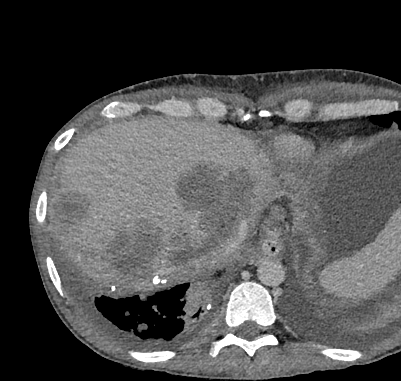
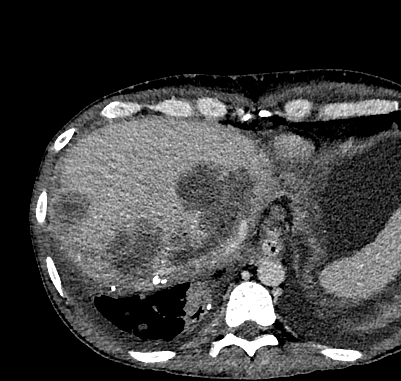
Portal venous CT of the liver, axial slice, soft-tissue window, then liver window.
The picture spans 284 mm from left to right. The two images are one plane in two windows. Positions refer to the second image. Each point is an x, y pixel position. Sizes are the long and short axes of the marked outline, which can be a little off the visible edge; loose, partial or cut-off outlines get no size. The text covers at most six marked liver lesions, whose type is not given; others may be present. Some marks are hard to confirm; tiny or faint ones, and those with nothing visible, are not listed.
This slice shows two marked liver lesions. (1) Hypoattenuating, poorly enhancing mass lesion, 133 by 57 mm overall, in the liver, at (222, 198). (2) 27 by 24 mm round hypoattenuating, poorly enhancing focal lesion in the right lobe, at (71, 208). Lesion 1's attenuation is about 40 HU; the adjacent liver is about 80 HU. It could be a cluster of lesions or two adjacent lesions that have merged.